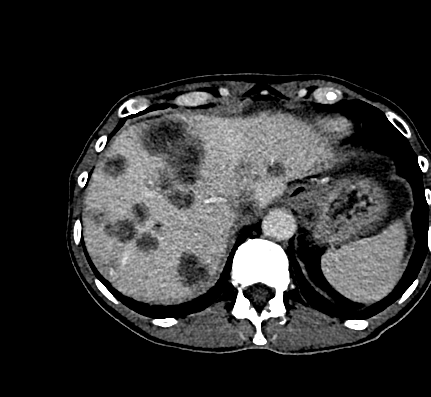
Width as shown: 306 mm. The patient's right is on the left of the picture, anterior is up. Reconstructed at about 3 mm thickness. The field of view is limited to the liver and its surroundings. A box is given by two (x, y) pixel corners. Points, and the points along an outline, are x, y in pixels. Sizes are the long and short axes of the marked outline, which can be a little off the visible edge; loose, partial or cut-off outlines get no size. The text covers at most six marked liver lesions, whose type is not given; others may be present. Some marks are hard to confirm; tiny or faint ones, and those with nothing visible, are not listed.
Liver CT, portal venous phase, axial slice, liver window.
- Findings: This slice shows eight marked areas, which belong to seven liver lesions. (1) Hypoattenuating, poorly enhancing lesion, 68 by 36 mm, in the liver, outline (162, 116) (178, 118) (185, 122) (203, 144) (204, 157) (200, 167) (200, 177) (191, 188) (193, 202) (185, 208) (177, 207) (155, 187) (154, 185) (162, 163) (157, 157) (151, 155) (143, 148) (139, 139) (142, 126) (148, 121). (2a) Poorly enhancing, hypoattenuating part, in the right hepatic lobe, at (126, 230). It is larger on the slices below. (3) Round poorly enhancing, hypoattenuating focal lesion, 28 by 24 mm, mostly in the right hepatic lobe, outline (185, 252) (199, 253) (210, 264) (212, 276) (207, 283) (200, 286) (186, 286) (181, 283) (177, 275) (177, 266) (181, 255). (4) 18 by 16 mm hypoattenuating, poorly enhancing lesion in the right liver lobe, outline (112, 155) (120, 155) (125, 159) (126, 162) (125, 170) (117, 176) (109, 175) (103, 169) (105, 159). (5) Poorly enhancing, hypoattenuating lesion, in the liver, at (247, 208). This slice passes near its upper end. (6) Rounded hypoattenuating, poorly enhancing lesion, 13 by 11 mm, in the liver, outline (274, 162) (278, 162) (282, 165) (284, 169) (283, 174) (275, 176) (268, 172) (268, 166).
- Appearance: Lesion 1 measures about 45 HU against about 95 HU in the liver around it.
- Impression: Multiple liver lesions, up to 6.8 cm here. All are hypoattenuating to the liver.